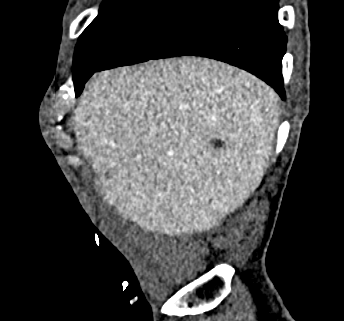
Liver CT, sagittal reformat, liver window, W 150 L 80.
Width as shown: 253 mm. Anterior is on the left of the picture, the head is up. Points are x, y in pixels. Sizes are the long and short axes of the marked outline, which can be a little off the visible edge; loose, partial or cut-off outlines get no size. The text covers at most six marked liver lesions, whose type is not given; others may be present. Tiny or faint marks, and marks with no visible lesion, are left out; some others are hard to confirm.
- Findings: Hypoattenuating lesion in the right hepatic lobe, about 11 x 7 mm.
- Appearance: It measures about 35 HU against about 105 HU in the liver around it. Its margin is well defined.
- Position: It lies at (216, 143).
- Impression: Hypoattenuating lesion in the right hepatic lobe, up to 1.1 cm here.